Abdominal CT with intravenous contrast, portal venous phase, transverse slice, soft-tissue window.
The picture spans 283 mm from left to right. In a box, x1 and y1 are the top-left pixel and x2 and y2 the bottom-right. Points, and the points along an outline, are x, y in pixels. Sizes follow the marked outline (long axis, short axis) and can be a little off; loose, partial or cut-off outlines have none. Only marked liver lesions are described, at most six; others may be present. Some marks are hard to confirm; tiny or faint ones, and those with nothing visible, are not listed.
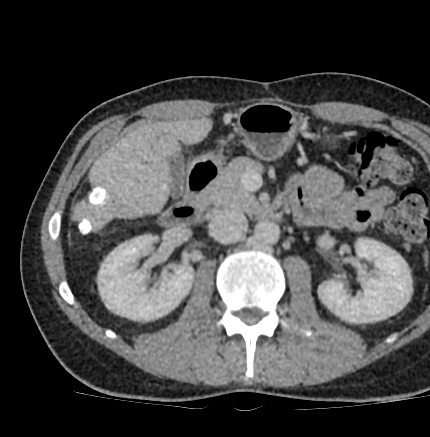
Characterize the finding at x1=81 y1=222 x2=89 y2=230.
Markedly hyperattenuating lesion in the right hepatic lobe, subcapsular, about 6 mm. At this size it is too small to characterize. A markedly hyperattenuating focus of over 300 HU lies within it at (85, 225).
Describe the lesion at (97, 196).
Hyperattenuating lesion in the right lobe. A markedly hyperattenuating focus of over 300 HU lies within it at (101, 196).